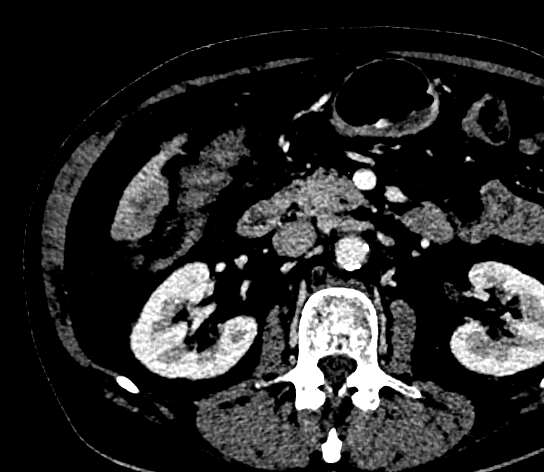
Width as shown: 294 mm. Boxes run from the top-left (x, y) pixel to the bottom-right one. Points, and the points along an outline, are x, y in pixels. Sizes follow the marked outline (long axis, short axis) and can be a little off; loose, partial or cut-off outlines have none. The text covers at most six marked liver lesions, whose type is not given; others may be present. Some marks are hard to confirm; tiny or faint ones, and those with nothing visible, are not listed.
CT of the liver with intravenous contrast, portal venous phase, axial image, liver window.
Findings: This slice shows a hypoattenuating focal lesion in the right lobe. It is larger on the slices above. Its attenuation is about 65 HU; the adjacent liver is about 90 HU. It lies at (142, 208).
Conclusion: Hypoattenuating focal lesion in the right lobe.